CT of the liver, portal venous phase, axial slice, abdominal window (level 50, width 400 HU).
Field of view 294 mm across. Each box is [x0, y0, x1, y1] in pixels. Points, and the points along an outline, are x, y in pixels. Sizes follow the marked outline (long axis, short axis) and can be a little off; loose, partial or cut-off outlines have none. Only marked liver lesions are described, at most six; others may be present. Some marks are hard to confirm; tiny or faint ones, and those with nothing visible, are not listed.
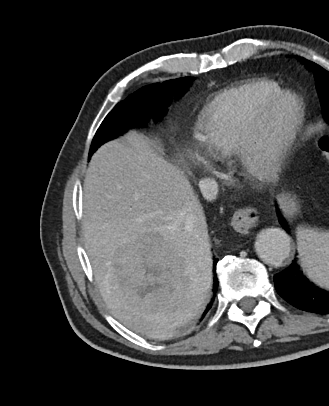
- Findings: This slice shows a large hypoattenuating mass in the right lobe.
- Appearance: It measures about 75 HU against about 95 HU in the liver around it.
- Position: It lies at (150, 267).
- Impression: Large hypoattenuating mass in the right lobe.